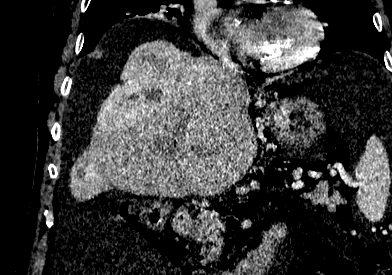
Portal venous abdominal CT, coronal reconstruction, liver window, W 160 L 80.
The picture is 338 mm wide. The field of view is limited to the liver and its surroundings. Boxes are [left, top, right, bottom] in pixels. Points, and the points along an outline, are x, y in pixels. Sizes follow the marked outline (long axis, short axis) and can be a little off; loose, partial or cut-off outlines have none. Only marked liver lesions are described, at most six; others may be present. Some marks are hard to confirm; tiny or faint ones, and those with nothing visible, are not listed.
At least four marked liver lesions are seen on this plane. (1) Hypoattenuating mass lesion in the liver, at (183, 108). (2) Slightly hyperattenuating mass lesion in the right lobe, at (84, 184). (3) 1.3 x 1.1 cm rounded poorly enhancing, hypoattenuating lesion in the right hepatic lobe, outline 149,89 153,89 158,92 159,97 157,100 150,101 145,97 145,93. (4) Lesion, in the right lobe, at (124, 105). Lesion 1's attenuation is about 70 HU; the adjacent liver is about 90 HU. It may consist of adjoining lesions.